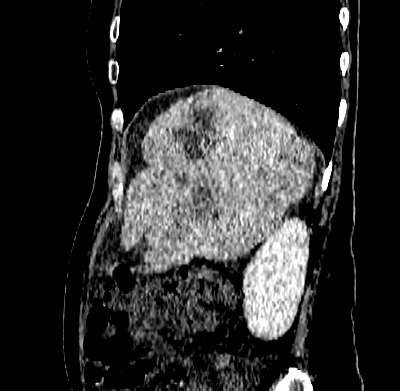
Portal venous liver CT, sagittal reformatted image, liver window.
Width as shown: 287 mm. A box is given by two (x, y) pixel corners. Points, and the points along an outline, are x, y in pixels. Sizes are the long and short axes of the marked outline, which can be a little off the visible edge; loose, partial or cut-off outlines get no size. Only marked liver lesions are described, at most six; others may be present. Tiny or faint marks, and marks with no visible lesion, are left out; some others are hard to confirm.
On this image: This plane shows two marked liver lesions. (1) Large hypoattenuating mass lesion, in the right lobe, at (190, 133). (2) Hypoattenuating focal lesion, in the right lobe, at (284, 156). Lesion 1 is hypoattenuating to the liver parenchyma by about 20 HU (70 versus 90 HU). It enhances only in part, measuring from about 30 to 100 HU. It could be a cluster of lesions or two adjacent lesions that have merged.
Conclusion: Multiple liver lesions in the right lobe.